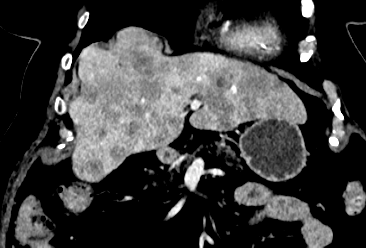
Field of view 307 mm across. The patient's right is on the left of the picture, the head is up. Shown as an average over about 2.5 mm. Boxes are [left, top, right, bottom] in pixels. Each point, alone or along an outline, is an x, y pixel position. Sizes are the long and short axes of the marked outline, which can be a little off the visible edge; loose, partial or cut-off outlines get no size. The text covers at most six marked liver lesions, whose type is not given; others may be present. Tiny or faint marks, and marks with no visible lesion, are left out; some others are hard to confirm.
Portal venous liver CT, coronal reconstruction, liver window.
Description: There are six marked areas on this plane; they are parts of two liver lesions. (1a) Large mildly hypoattenuating part, in the liver, at (142, 100). (1b) Large lobulated mildly hypoattenuating part in the left liver lobe, at (230, 96). (2) Round hypoattenuating focal lesion, 17 x 15 mm, in the right lobe, outline 92,160 98,160 102,166 102,174 98,178 92,178 85,172 84,169 85,164. (1c) 14 x 12 mm rounded hypoattenuating part in the liver, outline 114,146 120,146 124,150 125,155 121,160 116,160 111,155 111,150. (1d) Hypoattenuating part, 8 x 6 mm, in the left hepatic lobe, within [172, 87, 180, 93]. (1e) Hypoattenuating part, 5 mm, in the right hepatic lobe, within [101, 130, 105, 135]. Part 1a's attenuation is about 85 HU; the adjacent liver is about 100 HU. It could be a cluster of lesions or two adjacent lesions that have merged.
Summary: Multiple liver lesions in both lobes. All are hypoattenuating to the liver.